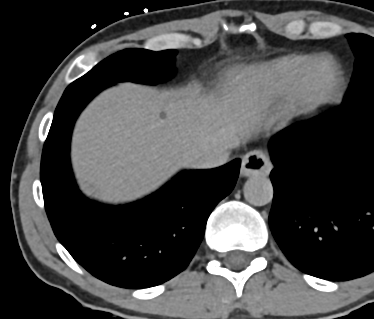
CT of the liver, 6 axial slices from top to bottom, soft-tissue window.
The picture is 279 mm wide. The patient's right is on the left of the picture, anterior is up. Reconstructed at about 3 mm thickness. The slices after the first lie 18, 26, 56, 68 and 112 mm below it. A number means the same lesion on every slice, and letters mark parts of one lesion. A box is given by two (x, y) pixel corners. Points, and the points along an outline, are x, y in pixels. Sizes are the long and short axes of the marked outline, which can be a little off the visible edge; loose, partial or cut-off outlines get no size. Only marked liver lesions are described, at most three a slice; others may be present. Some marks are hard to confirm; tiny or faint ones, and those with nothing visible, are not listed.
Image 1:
(1) There is a hypoattenuating lesion in the liver, measuring about 7 mm. It is too small to characterize. Position: (159, 110)-(166, 118).
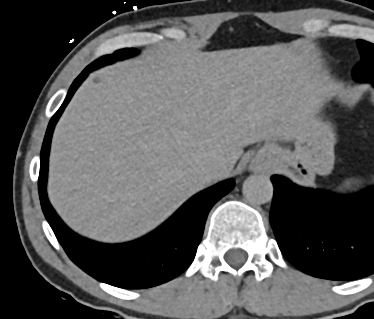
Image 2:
(2) Hypoattenuating focal lesion in the right hepatic lobe, toward the front, about 7 mm. At this size it is too small to characterize. Its bounding box is (92, 76)-(100, 83).
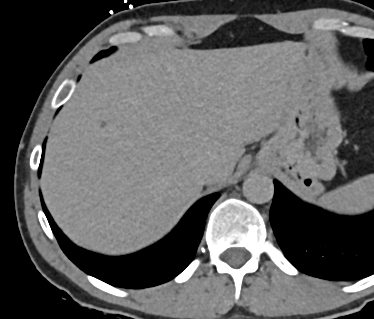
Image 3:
(3) Hypoattenuating focal lesion in the right lobe, about 6 mm. At this size it is too small to characterize. Position: (100, 120)-(106, 128).
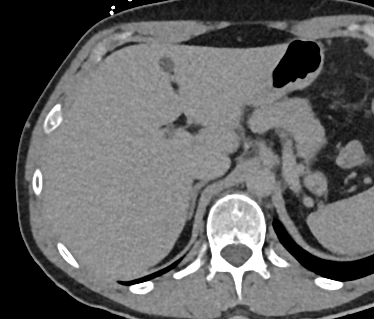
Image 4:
(4) There is a round hypoattenuating lesion in the liver, measuring about 12 x 10 mm. Its attenuation is about 10 HU; the adjacent liver is about 75 HU. Its margin is well defined. Position: (159, 57)-(173, 71).
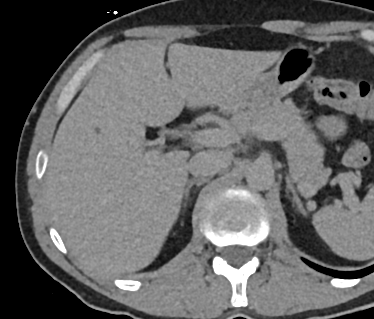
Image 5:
(5) There is a hypoattenuating lesion in the right lobe, measuring about 6 mm. It is too small to characterize. Position: (94, 127)-(100, 133).
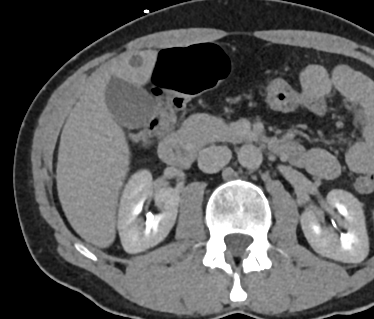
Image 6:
(6) A round hypoattenuating lesion is seen in the liver; it measures about 11 x 9 mm on this slice. Its attenuation is about 15 HU; the adjacent liver is about 70 HU. It is well circumscribed. It lies within (129, 55)-(142, 66).
Impression: Six marked liver lesions are seen on these slices. The largest has a longest axial diameter of 12 mm over all slices, spans 12 mm from top to bottom and holds about 0.81 mL.